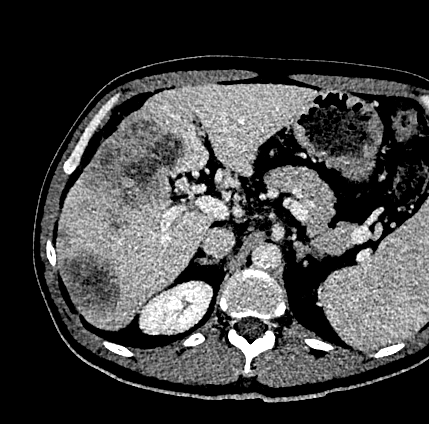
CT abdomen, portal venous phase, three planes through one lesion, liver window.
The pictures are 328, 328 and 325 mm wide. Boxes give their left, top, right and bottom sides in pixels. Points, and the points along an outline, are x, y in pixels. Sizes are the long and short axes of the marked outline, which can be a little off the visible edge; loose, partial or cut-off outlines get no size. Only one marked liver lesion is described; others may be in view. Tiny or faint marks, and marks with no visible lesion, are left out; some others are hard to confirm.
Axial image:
There is an oval hypoattenuating, poorly enhancing mass lesion in the right lobe, toward the back, subcapsular, measuring about 55 by 41 mm. It is hypoattenuating to the liver parenchyma by about 35 HU (50 versus 85 HU). Its edge follows (83, 253) (94, 254) (100, 259) (109, 262) (117, 275) (119, 284) (119, 298) (114, 310) (111, 312) (102, 315) (96, 315) (85, 311) (77, 306) (70, 294) (61, 272) (61, 262) (65, 258).
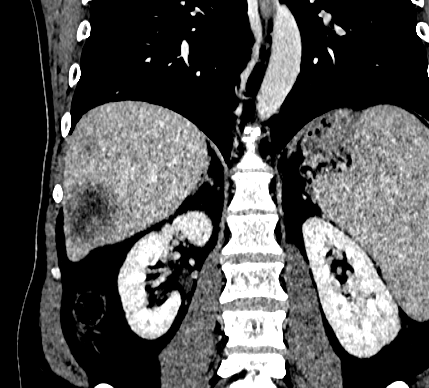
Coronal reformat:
52 by 43 mm. Its outline runs through (96, 183) (103, 183) (108, 185) (114, 194) (117, 196) (119, 211) (116, 225) (114, 229) (95, 242) (72, 242) (67, 237) (65, 230) (65, 206) (68, 197) (74, 188) (79, 187) (80, 185).
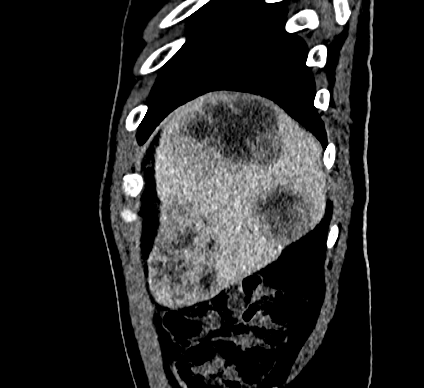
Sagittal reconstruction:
47 by 46 mm. Its outline runs through (277, 184) (286, 184) (296, 189) (297, 191) (302, 192) (311, 202) (313, 208) (313, 220) (309, 228) (298, 237) (283, 243) (271, 241) (267, 238) (262, 233) (260, 223) (253, 213) (253, 208) (259, 193) (263, 189) (273, 187).
Conclusion: The lesion is 4.6 x 4.8 x 4.7 cm in extent (transverse x anteroposterior x craniocaudal), about 50 mL.